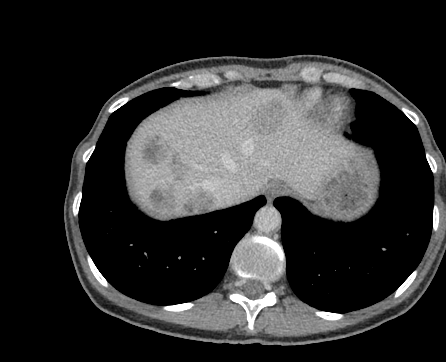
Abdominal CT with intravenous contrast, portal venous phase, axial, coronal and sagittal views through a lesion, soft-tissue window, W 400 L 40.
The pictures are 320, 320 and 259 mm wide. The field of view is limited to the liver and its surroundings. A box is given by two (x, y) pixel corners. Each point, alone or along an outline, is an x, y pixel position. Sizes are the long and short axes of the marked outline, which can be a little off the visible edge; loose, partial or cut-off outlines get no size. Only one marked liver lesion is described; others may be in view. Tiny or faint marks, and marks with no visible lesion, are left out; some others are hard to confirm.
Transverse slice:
This slice shows a hypoattenuating lesion in the left liver lobe, about 2.9 x 2.3 cm. Its attenuation is about 75 HU; the adjacent liver is about 100 HU. Outline: (271, 100) (278, 100) (283, 104) (286, 110) (284, 121) (281, 127) (273, 133) (259, 134) (252, 128) (250, 122) (251, 114) (257, 107).
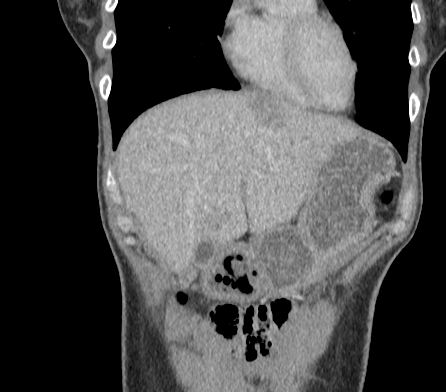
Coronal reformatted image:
3.4 x 2.5 cm. Its outline runs through (259, 89) (271, 89) (272, 91) (279, 92) (284, 98) (284, 125) (278, 129) (273, 129) (270, 126) (264, 125) (246, 104) (246, 99) (249, 93) (258, 91).
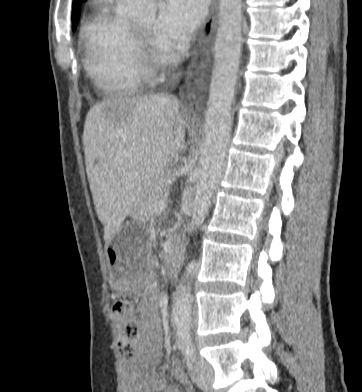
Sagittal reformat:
It lies at (117, 110).
Impression: Hypoattenuating lesion in the left liver lobe.